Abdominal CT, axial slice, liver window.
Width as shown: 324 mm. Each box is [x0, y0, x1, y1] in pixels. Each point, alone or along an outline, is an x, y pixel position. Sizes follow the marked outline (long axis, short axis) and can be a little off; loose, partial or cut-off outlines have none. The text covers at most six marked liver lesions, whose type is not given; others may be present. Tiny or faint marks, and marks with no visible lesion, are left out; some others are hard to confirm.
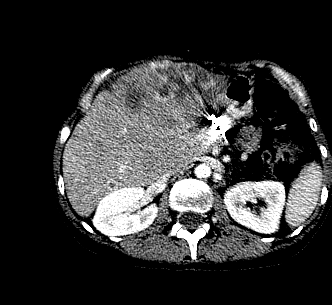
- Findings: Large hypoattenuating mass lesion in the liver.
- Appearance: It measures about 60 HU against about 80 HU in the liver around it. Its outline is notched, as when neighboring lesions touch.
- Position: (137, 92).
- Impression: Large hypoattenuating mass lesion in the liver on this slice.